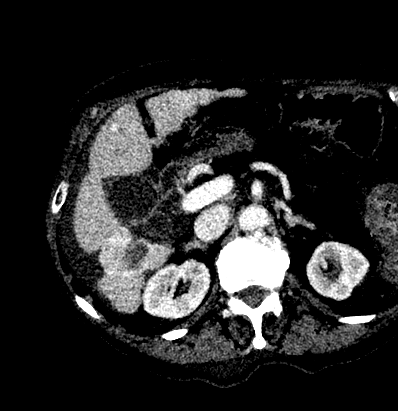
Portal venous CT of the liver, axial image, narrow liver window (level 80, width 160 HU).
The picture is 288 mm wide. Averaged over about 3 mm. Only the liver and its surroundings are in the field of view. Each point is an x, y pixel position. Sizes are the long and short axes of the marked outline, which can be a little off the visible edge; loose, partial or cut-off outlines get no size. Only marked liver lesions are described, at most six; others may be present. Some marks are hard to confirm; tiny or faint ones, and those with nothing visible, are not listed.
There is an oval poorly enhancing, hypoattenuating focal lesion in the right liver lobe, measuring about 22 by 17 mm. It measures about 55 HU against about 115 HU in the liver around it.